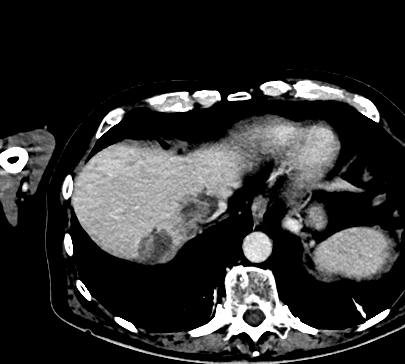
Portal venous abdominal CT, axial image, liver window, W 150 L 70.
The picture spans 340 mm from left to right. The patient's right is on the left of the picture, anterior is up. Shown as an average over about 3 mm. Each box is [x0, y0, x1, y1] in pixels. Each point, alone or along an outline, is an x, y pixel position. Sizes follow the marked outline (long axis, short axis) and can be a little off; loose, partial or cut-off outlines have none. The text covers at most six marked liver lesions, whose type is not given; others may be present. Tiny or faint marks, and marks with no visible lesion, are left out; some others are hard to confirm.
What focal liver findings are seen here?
One marked liver lesion appears as two separate parts on this slice. (1a) Lobulated poorly enhancing, hypoattenuating part in the liver, at (192, 209). (1b) Poorly enhancing, hypoattenuating part, 3.3 x 2.7 cm, in the right liver lobe, toward the back, subcapsular, within [138, 230, 173, 263].
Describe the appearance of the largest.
Part 1a's attenuation is about 55 HU; the adjacent liver is about 90 HU. Its outline is notched, as when neighboring lesions touch.